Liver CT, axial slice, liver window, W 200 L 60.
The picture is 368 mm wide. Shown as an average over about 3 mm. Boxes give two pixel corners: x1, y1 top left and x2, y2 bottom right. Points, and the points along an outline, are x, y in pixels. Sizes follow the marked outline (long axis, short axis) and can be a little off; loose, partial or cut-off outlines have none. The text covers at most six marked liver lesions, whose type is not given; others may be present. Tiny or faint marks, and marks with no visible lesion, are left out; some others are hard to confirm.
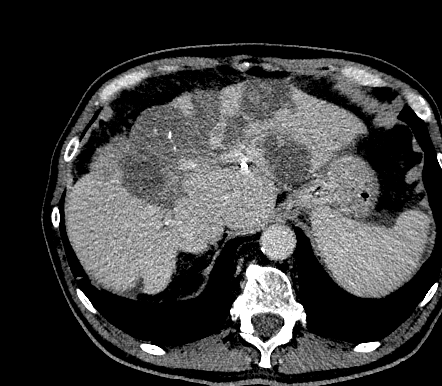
Description: This slice shows two marked areas that join into one lesion outside it. (1a) Hypoattenuating part in the liver, 172 x 76 mm overall, within x1=103 y1=76 x2=294 y2=208. (1b) Hypoattenuating part, 52 x 38 mm, in the left lobe, outline 276,130 289,133 297,141 303,144 310,152 311,165 308,172 307,179 304,183 300,185 281,185 277,183 266,167 265,164 266,163 259,146 259,143 268,133. Part 1a's attenuation is about 40 HU; the adjacent liver is about 80 HU. It could be a cluster of lesions or two adjacent lesions that have merged.